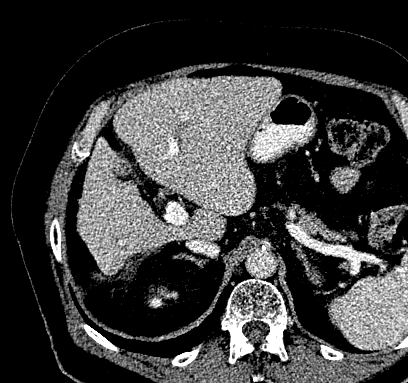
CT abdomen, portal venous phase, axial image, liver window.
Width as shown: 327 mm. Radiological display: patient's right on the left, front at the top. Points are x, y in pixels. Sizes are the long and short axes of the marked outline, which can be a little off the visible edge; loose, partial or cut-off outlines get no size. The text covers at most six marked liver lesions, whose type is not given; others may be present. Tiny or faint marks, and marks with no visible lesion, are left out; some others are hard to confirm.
This slice shows a poorly enhancing, hypoattenuating lesion in the right lobe. This slice passes near its lower end. It is hypoattenuating to the liver parenchyma by about 35 HU (55 versus 90 HU). Position: (122, 166).